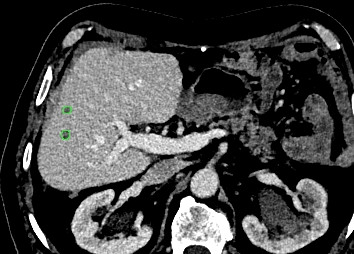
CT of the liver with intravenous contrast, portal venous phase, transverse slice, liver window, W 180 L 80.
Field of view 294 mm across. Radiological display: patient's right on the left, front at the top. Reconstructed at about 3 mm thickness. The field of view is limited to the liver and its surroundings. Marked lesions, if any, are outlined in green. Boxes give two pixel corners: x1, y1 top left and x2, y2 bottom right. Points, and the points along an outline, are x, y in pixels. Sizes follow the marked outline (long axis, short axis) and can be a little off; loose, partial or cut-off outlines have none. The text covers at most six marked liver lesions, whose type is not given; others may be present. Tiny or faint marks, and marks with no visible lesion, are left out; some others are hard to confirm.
Two marked liver lesions are seen on this slice. (1) 7 mm hypoattenuating lesion in the right lobe, at (65, 134). (2) Hypoattenuating focal lesion, 6 mm, in the right hepatic lobe, at (67, 109). At this size, lesion 2 is too small to characterize.